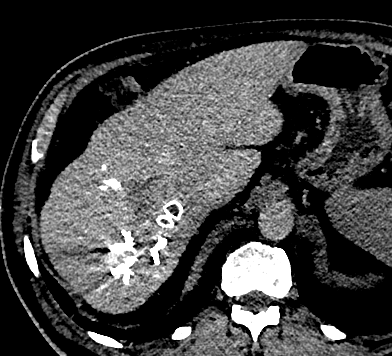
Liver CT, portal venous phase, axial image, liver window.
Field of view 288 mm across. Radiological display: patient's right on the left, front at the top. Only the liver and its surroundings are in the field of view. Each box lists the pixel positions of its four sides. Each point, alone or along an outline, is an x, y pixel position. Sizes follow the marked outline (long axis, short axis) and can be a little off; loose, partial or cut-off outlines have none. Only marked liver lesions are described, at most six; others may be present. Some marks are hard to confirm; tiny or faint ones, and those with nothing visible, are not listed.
On this image: Hypoattenuating lesion in the right liver lobe. This slice passes near its lower end. It measures about 60 HU against about 90 HU in the liver around it. It lies at (142, 189).
Summary: Hypoattenuating lesion in the right liver lobe on this slice.